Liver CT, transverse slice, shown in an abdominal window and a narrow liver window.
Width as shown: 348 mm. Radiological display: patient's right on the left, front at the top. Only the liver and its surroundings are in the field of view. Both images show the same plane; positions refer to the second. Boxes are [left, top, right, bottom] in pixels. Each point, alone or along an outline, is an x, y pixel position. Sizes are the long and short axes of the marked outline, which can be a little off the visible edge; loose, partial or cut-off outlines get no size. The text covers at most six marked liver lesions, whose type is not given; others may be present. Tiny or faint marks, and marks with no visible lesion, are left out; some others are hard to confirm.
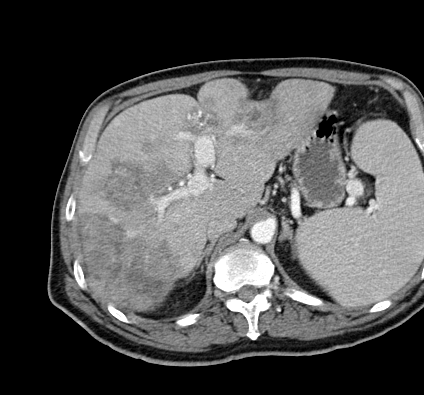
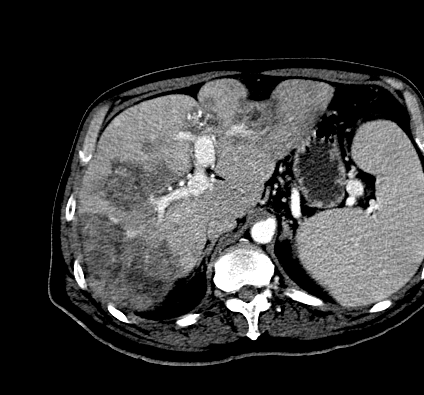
Findings: This slice shows at least six marked areas, which belong to at least two liver lesions. (1a) 88 by 57 mm hypoattenuating part in the right hepatic lobe, within [83, 218, 176, 301]. (1b) 62 by 45 mm hypoattenuating part mainly in the right lobe, within [103, 158, 176, 212]. (1c) 42 by 28 mm hypoattenuating part in the left hepatic lobe, abutting the liver capsule, within [234, 98, 284, 134]. (1d) Hypoattenuating part, 14 by 12 mm, in the right lobe, toward the front, within [142, 141, 158, 154]. (2) Hypoattenuating lesion, in the left hepatic lobe, at (212, 122). (1e) Hypoattenuating part in the left lobe, at (238, 139). Part 1a's attenuation is about 60 HU; the adjacent liver is about 95 HU.
Conclusion: Multiple liver lesions in both lobes, up to 8.8 cm here. All are hypoattenuating to the liver.